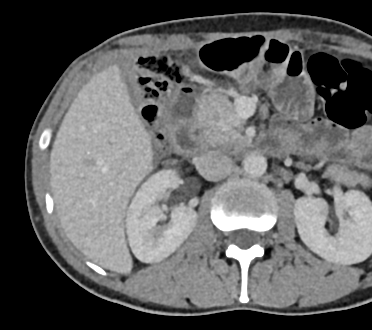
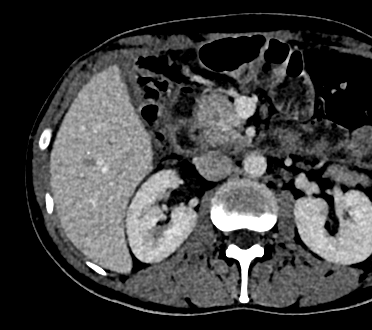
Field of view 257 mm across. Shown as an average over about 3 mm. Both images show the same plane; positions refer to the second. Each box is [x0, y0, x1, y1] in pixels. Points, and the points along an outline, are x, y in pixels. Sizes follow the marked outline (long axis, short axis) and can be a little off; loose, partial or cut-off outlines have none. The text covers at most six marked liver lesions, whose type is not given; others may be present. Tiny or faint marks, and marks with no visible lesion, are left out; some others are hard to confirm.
CT abdomen with intravenous contrast, portal venous phase, transverse slice, soft-tissue window, then liver window.
A hypoattenuating focal lesion is seen in the right liver lobe; it measures about 8 by 6 mm on this slice. It lies within [84, 158, 95, 166].